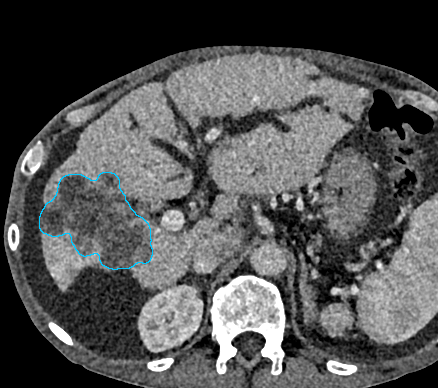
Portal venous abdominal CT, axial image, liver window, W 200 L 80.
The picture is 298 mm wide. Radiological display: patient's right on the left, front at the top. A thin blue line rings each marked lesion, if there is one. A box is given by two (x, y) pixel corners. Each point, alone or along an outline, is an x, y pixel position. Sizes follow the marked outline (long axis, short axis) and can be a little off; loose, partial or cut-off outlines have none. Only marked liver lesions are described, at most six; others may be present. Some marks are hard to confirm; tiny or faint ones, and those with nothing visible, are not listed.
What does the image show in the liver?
Hypoattenuating lesion in the right lobe, about 81 by 58 mm.
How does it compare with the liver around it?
It measures about 50 HU against about 95 HU in the liver around it. It enhances only in part, measuring from about 25 to 80 HU.